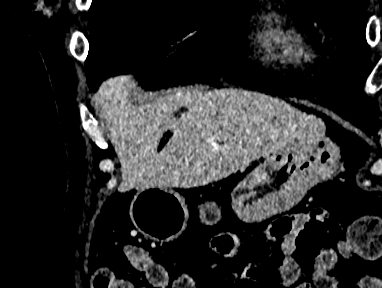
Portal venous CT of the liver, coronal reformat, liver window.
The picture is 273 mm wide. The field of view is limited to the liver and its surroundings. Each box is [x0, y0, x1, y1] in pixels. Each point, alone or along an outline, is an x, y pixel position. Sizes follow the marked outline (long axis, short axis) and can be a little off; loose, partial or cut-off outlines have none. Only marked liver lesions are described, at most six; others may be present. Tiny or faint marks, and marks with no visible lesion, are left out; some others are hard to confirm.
Findings: Hypoattenuating focal lesion in the liver, about 1.1 x 0.6 cm. Its bounding box is [173, 106, 186, 118].
Impression: Hypoattenuating focal lesion in the liver, up to 1.1 cm here.